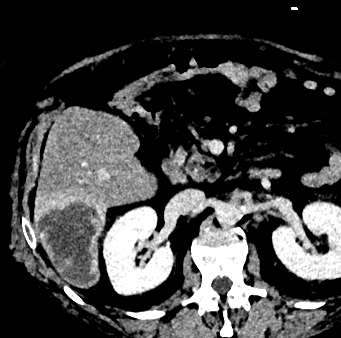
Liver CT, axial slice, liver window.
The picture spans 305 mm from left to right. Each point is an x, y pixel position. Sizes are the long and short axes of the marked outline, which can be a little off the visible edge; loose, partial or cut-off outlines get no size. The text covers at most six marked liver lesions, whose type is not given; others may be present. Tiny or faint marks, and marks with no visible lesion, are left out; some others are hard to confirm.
- Findings: This slice shows a hypoattenuating lesion in the right lobe, about 7.4 x 5.4 cm.
- Appearance: Its attenuation is about 20 HU; the adjacent liver is about 75 HU.
- Impression: Hypoattenuating lesion in the right lobe, 7.4 cm on this slice.